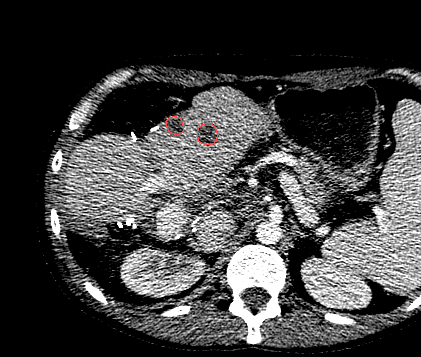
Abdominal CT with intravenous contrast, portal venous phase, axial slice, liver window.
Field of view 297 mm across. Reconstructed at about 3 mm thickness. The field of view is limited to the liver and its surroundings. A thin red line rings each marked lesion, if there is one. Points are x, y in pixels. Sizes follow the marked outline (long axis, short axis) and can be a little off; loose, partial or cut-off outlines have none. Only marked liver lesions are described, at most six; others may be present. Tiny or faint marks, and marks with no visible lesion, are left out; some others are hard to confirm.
Two marked liver lesions are seen on this slice. (1) Rounded poorly enhancing, hypoattenuating lesion, 1.4 x 1.3 cm, in the liver, at (207, 134). (2) Hypoattenuating lesion, 1.3 x 1.1 cm, in the liver, at (174, 124). Lesion 1's attenuation is about 50 HU; the adjacent liver is about 90 HU.